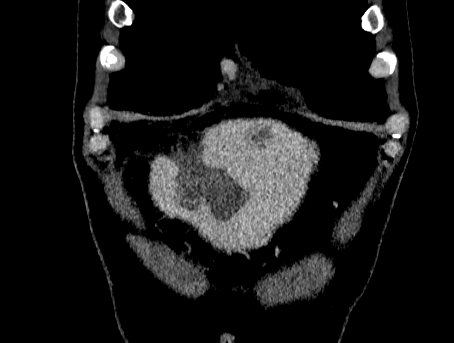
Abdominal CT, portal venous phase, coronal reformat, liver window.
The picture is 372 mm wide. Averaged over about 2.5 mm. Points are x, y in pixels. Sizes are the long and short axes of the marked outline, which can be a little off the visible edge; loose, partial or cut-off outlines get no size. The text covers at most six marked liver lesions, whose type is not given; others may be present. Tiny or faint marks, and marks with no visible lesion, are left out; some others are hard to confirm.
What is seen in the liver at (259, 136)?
Hypoattenuating lesion in the left lobe. It measures about 75 HU against about 105 HU in the liver around it.
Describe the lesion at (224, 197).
Large hypoattenuating, poorly enhancing lesion mostly in the left hepatic lobe. Its attenuation is about 50 HU; the adjacent liver is about 105 HU. It may consist of adjoining lesions.